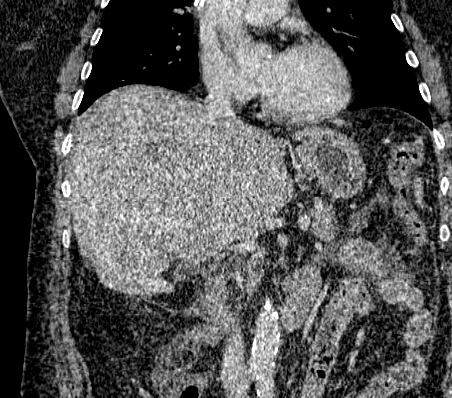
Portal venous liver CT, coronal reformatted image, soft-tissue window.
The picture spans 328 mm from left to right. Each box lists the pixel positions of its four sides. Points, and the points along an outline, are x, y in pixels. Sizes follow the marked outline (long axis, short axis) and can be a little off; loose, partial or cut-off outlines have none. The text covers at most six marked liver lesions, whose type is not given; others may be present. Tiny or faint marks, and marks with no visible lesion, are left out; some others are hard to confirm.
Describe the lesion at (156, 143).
Mass with heterogeneous contrast enhancement mainly in the right lobe. It enhances only in part, measuring from about 10 to 125 HU.
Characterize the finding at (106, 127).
Lesion with heterogeneous contrast enhancement in the right hepatic lobe. It enhances only in part, measuring from about 25 to 115 HU.
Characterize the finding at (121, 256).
Poorly enhancing, hypoattenuating lesion in the right hepatic lobe. It is hypoattenuating to the liver parenchyma by about 35 HU (60 versus 95 HU).